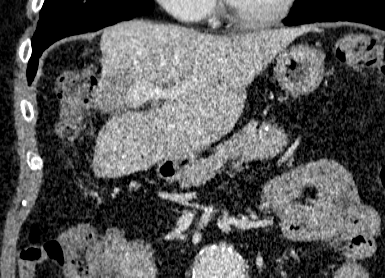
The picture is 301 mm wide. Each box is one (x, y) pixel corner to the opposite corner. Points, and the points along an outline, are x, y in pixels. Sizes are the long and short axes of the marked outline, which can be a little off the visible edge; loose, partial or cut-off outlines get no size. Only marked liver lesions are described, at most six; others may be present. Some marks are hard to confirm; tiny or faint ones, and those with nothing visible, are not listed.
Portal venous abdominal CT, coronal reformatted image, abdominal window (level 50, width 350 HU).
Oval hypoattenuating lesion in the liver, about 3.7 x 2.4 cm. It is hypoattenuating to the liver parenchyma by about 35 HU (70 versus 105 HU). Its edge follows 117,69 130,69 134,73 135,78 132,85 129,88 126,103 123,107 113,110 103,107 99,100 99,92 104,82 104,78.